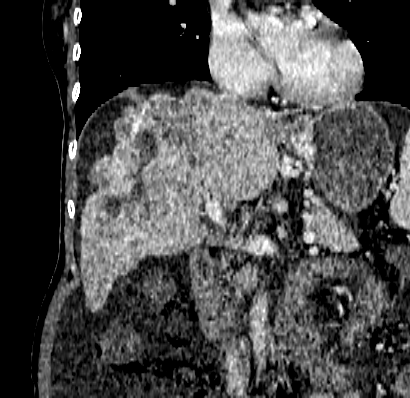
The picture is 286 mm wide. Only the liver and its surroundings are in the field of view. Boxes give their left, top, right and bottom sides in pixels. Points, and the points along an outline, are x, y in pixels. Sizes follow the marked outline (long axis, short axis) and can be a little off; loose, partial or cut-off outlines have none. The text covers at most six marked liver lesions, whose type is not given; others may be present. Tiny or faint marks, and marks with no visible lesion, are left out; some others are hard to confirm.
CT of the upper abdomen with intravenous contrast, portal venous phase, coronal reformatted image, liver window, W 200 L 80.
This plane shows a large hypoattenuating lesion mostly in the right hepatic lobe. Its attenuation is about 80 HU; the adjacent liver is about 105 HU. It enhances only in part, measuring from about 30 to 125 HU. Its outline is notched, as when neighboring lesions touch. Position: (173, 123).